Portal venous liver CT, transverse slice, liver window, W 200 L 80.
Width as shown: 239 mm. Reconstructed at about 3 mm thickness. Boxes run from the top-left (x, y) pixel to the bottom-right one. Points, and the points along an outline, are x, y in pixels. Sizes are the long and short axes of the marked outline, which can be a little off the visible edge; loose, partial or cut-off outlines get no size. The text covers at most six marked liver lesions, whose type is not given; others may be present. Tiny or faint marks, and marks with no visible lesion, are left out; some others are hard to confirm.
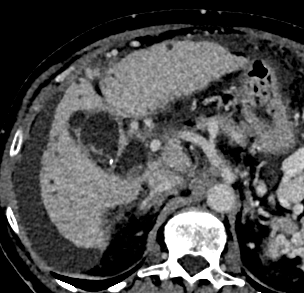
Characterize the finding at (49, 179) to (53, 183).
Hypoattenuating focal lesion in the right liver lobe, about 0.4 cm. It is too small to characterize.
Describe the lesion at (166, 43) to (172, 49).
Hypoattenuating lesion in the left lobe, about 0.6 cm. It is too small to characterize.